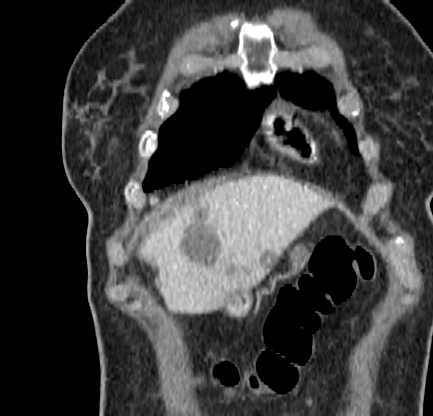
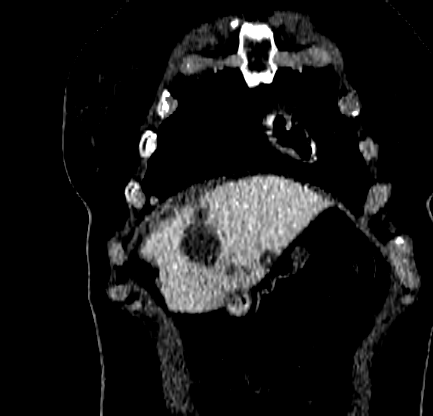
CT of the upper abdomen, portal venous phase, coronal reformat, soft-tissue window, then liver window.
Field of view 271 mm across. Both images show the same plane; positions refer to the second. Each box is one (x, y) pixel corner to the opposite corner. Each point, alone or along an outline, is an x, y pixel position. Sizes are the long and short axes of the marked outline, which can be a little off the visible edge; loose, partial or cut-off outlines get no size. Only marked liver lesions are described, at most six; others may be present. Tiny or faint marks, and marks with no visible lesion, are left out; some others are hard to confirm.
Description: Three marked liver lesions are seen on this plane. (1) Poorly enhancing, hypoattenuating mass, 3.7 x 2.5 cm, in the liver, outline 198,208 203,208 206,211 205,223 209,227 213,227 219,243 219,255 214,265 196,265 196,262 190,261 180,249 184,230 190,224 195,223 194,211 197,211. (2) Rounded hypoattenuating lesion, 1.1 x 1.0 cm, in the left hepatic lobe, abutting the liver capsule, outline 263,253 273,253 275,256 274,265 272,265 271,268 263,268 263,266 260,265 260,256 262,256. (3) Hypoattenuating lesion, 0.7 cm, in the left hepatic lobe, outline 228,266 233,266 235,269 234,274 226,274. Lesion 3 is too small to characterize. Lesion 1's attenuation is about 45 HU; the adjacent liver is about 130 HU. Its margin is well defined.
Impression: Multiple liver lesions, up to 3.7 cm here. All are hypoattenuating to the liver.